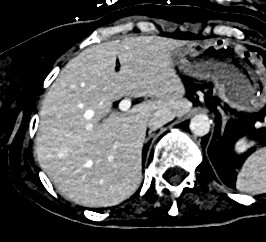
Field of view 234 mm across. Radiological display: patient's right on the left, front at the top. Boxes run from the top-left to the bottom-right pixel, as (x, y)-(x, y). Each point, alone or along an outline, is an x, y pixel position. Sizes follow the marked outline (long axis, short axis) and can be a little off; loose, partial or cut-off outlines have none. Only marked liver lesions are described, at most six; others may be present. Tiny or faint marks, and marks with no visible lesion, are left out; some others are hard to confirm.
CT of the upper abdomen with intravenous contrast, portal venous phase, axial slice, liver window, W 150 L 80.
{"findings": "A rounded hyperattenuating focal lesion is seen in the right hepatic lobe; it measures about 10 x 9 mm on this slice.", "appearance": "Its attenuation is about 130 HU; the adjacent liver is about 105 HU.", "position": "(58, 150) (66, 150) (68, 153) (62, 159) (57, 156).", "impression": "Rounded hyperattenuating focal lesion, 1.0 cm, in the right hepatic lobe."}